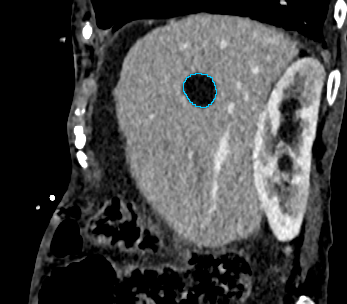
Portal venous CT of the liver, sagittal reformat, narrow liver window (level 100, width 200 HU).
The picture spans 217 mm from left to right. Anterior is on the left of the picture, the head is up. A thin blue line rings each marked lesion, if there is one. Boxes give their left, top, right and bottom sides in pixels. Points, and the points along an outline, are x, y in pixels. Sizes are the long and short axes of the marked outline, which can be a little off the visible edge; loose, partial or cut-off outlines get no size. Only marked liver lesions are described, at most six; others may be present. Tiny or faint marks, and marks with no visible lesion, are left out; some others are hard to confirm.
FINDINGS: There is a round hypoattenuating lesion in the right lobe, measuring about 22 by 19 mm. It measures about 10 HU against about 110 HU in the liver around it. It is well circumscribed.
IMPRESSION: Round hypoattenuating lesion in the right lobe, 2.2 cm on this plane.